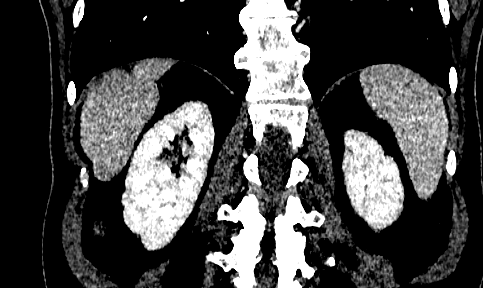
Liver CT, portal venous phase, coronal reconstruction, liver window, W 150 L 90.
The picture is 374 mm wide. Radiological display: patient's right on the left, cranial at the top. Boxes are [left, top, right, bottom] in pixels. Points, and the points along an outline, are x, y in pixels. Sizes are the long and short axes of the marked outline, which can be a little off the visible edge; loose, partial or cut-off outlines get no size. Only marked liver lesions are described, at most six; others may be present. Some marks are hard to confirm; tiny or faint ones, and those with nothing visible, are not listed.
There is a hypoattenuating focal lesion in the right hepatic lobe, subcapsular, measuring about 0.7 cm. At this size it is too small to characterize. Position: [125, 65, 131, 73].